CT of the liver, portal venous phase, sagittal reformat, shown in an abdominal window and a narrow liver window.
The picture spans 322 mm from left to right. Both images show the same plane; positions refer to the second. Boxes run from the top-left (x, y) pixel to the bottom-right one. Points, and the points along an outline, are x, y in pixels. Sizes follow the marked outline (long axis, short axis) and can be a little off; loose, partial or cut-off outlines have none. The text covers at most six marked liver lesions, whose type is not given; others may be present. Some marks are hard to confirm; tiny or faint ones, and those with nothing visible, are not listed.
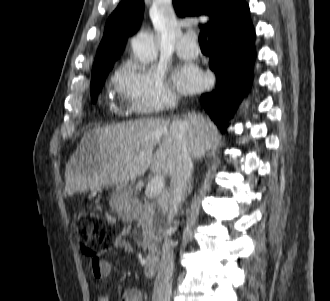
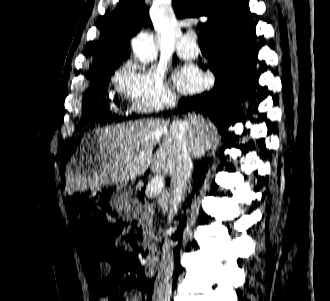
Hypoattenuating, poorly enhancing lesion in the left hepatic lobe, about 4.8 x 3.2 cm. Its attenuation is about 35 HU; the adjacent liver is about 70 HU. Its edge follows 89,131 95,131 98,137 98,151 101,165 99,169 94,171 91,175 85,177 84,175 75,175 74,173 70,173 67,169 67,164 75,147 79,144 84,135.